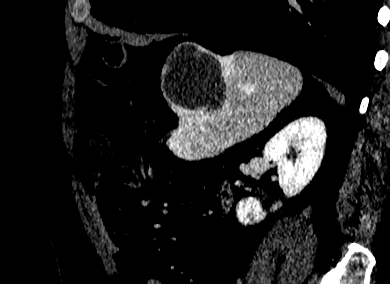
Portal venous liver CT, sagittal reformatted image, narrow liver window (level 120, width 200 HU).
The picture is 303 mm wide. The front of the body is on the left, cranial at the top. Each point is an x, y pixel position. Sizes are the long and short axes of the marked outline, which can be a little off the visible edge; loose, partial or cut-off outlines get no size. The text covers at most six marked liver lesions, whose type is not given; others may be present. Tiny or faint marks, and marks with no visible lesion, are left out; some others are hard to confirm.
Findings: This plane shows a hypoattenuating, poorly enhancing lesion in the liver, subcapsular, about 58 by 48 mm. It measures about 40 HU against about 140 HU in the liver around it.
Impression: Hypoattenuating, poorly enhancing lesion in the liver, up to 5.8 cm here.